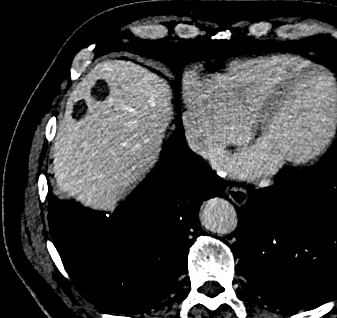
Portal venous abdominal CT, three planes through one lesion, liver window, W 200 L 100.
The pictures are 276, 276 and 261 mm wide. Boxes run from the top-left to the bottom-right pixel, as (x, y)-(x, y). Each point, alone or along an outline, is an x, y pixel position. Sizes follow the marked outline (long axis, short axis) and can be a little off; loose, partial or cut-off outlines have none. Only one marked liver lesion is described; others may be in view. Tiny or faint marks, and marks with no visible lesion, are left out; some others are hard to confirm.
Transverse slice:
Hypoattenuating focal lesion in the liver, about 17 by 15 mm. It measures about 15 HU against about 125 HU in the liver around it. It is well defined. Position: (91, 80)-(108, 100).
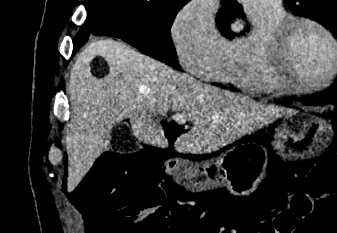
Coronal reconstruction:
19 by 15 mm. Position: (90, 56)-(108, 77).
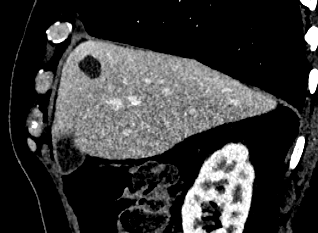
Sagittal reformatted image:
20 by 16 mm. Location on the image: (79, 55)-(100, 77).
IMPRESSION: The lesion is 1.6 x 1.8 x 1.9 cm in extent (transverse x anteroposterior x craniocaudal), about 2.5 mL.